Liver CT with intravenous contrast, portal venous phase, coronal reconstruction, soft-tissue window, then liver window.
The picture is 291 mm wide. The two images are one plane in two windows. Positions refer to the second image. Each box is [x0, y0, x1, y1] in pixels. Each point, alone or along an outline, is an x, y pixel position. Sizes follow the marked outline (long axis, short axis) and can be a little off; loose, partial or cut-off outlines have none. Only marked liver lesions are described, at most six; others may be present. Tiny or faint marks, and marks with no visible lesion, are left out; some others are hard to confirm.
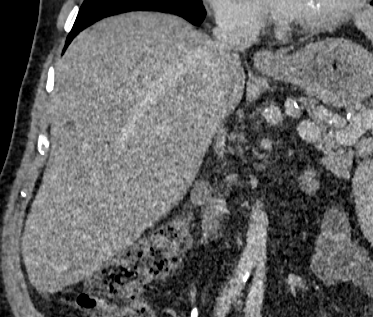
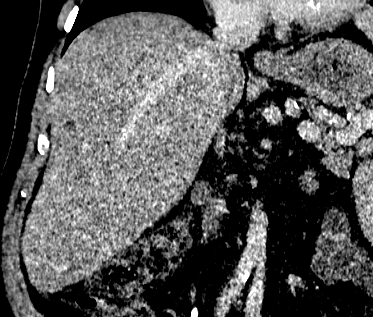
This plane shows a hypoattenuating focal lesion in the right hepatic lobe, about 9 by 7 mm. At this size it is too small to characterize. Outline: 68,120 71,120 74,123 74,128 67,128 64,126 64,124.